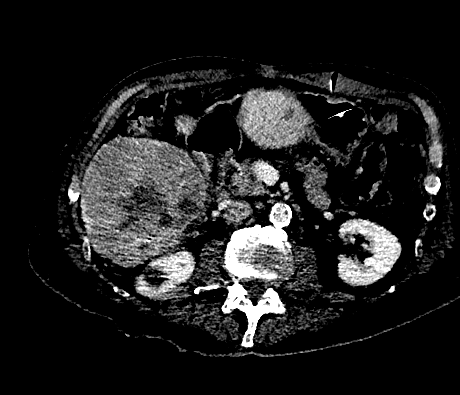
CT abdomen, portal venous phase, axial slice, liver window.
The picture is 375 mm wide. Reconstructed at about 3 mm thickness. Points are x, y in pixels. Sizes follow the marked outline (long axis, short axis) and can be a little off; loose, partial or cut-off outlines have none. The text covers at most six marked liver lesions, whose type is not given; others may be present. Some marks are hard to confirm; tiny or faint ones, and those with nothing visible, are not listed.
Three marked liver lesions are seen on this slice. (1) Rounded hypoattenuating mass lesion, 108 by 95 mm, mainly in the right lobe, subcapsular, at (140, 196). (2) 10 by 7 mm oval hypoattenuating lesion in the left hepatic lobe, at (289, 114). (3) Hypoattenuating lesion, in the left hepatic lobe, at (242, 114). Lesion 1's attenuation is about 80 HU; the adjacent liver is about 110 HU. It is partially enhancing, ranging from about 35 to 105 HU.